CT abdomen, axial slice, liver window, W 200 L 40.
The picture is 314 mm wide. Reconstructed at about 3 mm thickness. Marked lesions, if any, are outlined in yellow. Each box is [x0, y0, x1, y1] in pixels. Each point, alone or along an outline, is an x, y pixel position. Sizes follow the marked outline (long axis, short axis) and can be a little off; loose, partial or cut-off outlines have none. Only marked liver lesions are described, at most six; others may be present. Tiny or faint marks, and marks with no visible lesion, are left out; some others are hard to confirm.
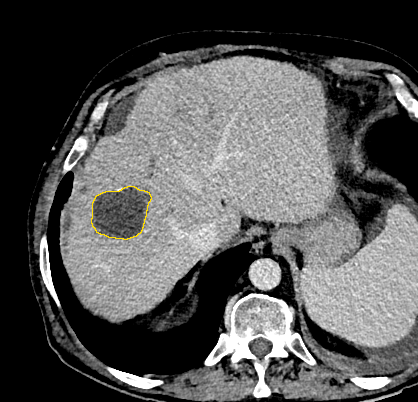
- Findings: This slice shows a hypoattenuating lesion in the right hepatic lobe, about 48 by 38 mm.
- Appearance: It is hypoattenuating to the liver parenchyma by about 60 HU (5 versus 65 HU). It is well defined.
- Impression: Hypoattenuating lesion, 4.8 cm, in the right hepatic lobe.